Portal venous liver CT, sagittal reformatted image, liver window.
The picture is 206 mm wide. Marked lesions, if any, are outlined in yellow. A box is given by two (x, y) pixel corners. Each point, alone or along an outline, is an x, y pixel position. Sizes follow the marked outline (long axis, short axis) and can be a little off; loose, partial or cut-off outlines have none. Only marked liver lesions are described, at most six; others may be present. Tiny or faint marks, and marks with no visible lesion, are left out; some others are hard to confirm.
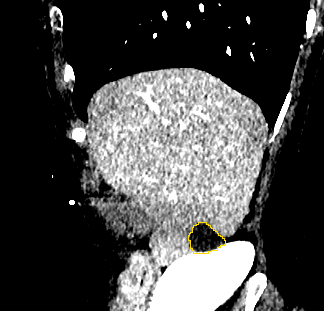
Findings: There is a hypoattenuating focal lesion in the right lobe, measuring about 23 by 19 mm. It is hypoattenuating to the liver parenchyma by about 145 HU (25 versus 170 HU).
Summary: Hypoattenuating focal lesion in the right lobe, 2.3 cm on this plane.